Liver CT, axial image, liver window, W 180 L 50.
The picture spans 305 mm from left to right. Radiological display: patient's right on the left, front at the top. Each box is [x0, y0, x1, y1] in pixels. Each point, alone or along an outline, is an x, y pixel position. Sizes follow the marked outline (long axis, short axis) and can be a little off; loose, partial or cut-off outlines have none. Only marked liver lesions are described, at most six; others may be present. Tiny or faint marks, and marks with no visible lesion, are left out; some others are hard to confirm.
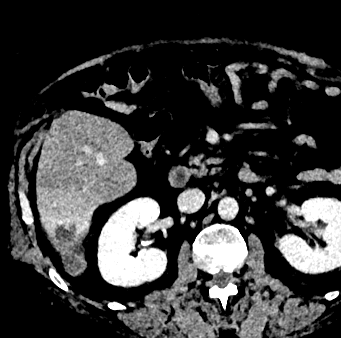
Description: This slice shows a lobulated hypoattenuating lesion in the right lobe, toward the back, subcapsular. This slice passes near its lower end. Its attenuation is about 40 HU; the adjacent liver is about 65 HU. It could be a cluster of lesions or two adjacent lesions that have merged. It lies at (66, 237).
Impression: Lobulated hypoattenuating lesion in the right lobe on this slice.